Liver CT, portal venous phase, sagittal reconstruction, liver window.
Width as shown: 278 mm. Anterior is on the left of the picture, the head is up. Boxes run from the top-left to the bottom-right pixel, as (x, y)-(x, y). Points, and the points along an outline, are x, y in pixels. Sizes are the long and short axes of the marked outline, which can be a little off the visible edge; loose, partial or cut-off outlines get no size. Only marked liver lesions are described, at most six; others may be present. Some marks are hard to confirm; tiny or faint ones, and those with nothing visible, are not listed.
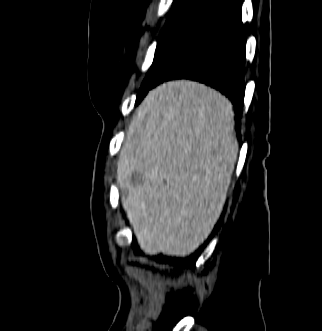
Description: This plane shows at least two marked liver lesions. (1) 14 x 13 mm hypoattenuating focal lesion in the right lobe, outline (132, 171) (140, 171) (140, 173) (143, 176) (143, 182) (141, 184) (131, 184) (129, 180) (129, 176) (132, 173). (2) Hypoattenuating focal lesion, in the right lobe, at (163, 181). Lesion 1 measures about 85 HU against about 115 HU in the liver around it.
Summary: Multiple liver lesions in the right lobe, up to 1.4 cm here.